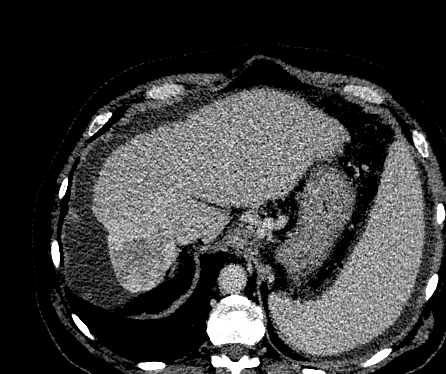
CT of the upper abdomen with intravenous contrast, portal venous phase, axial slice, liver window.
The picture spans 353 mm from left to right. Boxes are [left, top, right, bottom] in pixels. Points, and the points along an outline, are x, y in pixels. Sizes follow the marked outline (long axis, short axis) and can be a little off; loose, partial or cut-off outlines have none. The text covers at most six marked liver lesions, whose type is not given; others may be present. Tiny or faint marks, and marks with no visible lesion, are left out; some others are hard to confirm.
Description: This slice shows a slightly hypoattenuating lesion in the right lobe, posteriorly. It measures about 70 HU against about 85 HU in the liver around it. It lies at (139, 261).
Impression: Slightly hypoattenuating lesion in the right lobe on this slice.